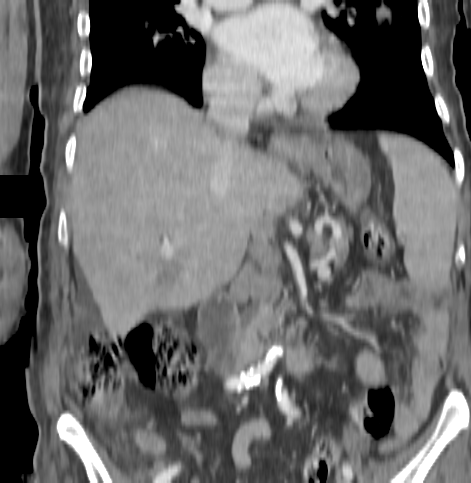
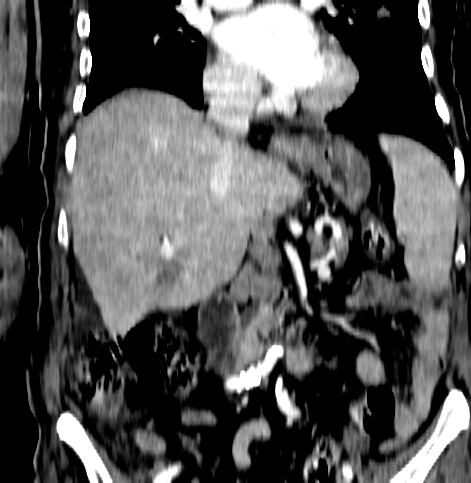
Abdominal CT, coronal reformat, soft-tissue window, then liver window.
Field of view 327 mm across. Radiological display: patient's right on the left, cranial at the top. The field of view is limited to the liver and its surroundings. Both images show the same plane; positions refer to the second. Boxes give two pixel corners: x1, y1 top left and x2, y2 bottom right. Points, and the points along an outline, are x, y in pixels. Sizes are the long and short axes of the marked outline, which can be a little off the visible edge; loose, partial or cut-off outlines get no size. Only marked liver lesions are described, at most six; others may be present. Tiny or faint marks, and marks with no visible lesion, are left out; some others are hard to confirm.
On this image: Hypoattenuating lesion in the right liver lobe, about 2.3 x 1.9 cm. Its attenuation is about 50 HU; the adjacent liver is about 80 HU. Outline: 171,260 176,260 176,262 181,263 181,266 183,267 181,284 179,287 158,287 155,280 156,274 158,273 160,267 164,266 164,263 170,263.
Conclusion: Hypoattenuating lesion in the right liver lobe, up to 2.3 cm here.